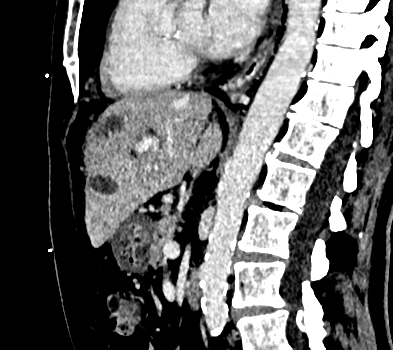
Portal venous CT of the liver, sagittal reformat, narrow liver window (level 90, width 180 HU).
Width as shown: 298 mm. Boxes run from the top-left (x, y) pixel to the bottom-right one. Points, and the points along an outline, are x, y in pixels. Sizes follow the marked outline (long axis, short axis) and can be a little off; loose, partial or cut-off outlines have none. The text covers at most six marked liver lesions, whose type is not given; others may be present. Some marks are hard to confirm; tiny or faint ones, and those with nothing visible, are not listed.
Two marked liver lesions are seen on this plane. (1) 24 x 14 mm poorly enhancing, hypoattenuating lesion in the left hepatic lobe, outline 110,115 120,116 122,119 122,126 119,130 110,132 106,138 100,138 99,136 95,135 95,129 104,116. (2) Hypoattenuating lesion in the left lobe, at (104, 185). Only its margin lies in this plane. Lesion 1's attenuation is about 50 HU; the adjacent liver is about 100 HU.